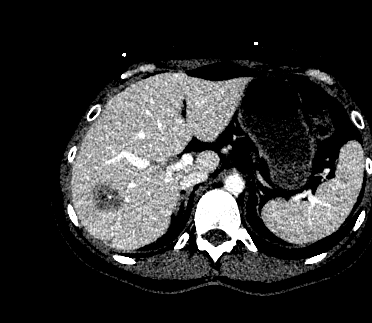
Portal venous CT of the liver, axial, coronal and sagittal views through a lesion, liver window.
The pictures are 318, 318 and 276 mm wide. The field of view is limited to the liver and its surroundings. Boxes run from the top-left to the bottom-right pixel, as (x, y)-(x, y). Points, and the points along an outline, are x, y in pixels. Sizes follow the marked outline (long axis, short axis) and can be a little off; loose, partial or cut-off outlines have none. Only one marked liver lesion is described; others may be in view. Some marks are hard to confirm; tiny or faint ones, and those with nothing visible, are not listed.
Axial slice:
A hypoattenuating lesion is seen in the right hepatic lobe; it measures about 29 x 23 mm on this slice. It is hypoattenuating to the liver parenchyma by about 45 HU (90 versus 135 HU). Its edge follows (98, 183) (108, 184) (118, 191) (122, 198) (122, 203) (118, 209) (103, 210) (97, 208) (94, 205) (91, 199) (91, 191) (92, 188).
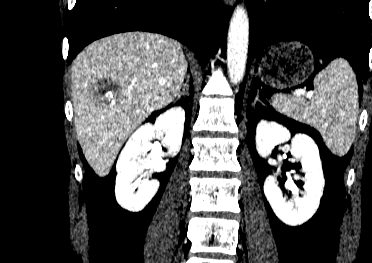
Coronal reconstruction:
28 x 23 mm. Its outline runs through (106, 77) (113, 79) (121, 88) (121, 91) (120, 94) (110, 103) (107, 104) (98, 103) (94, 101) (91, 97) (90, 94) (91, 87) (98, 79).
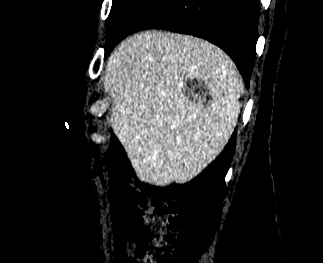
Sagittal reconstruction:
29 x 22 mm. Outline: (192, 77) (200, 78) (207, 84) (211, 95) (211, 100) (207, 105) (194, 103) (188, 100) (184, 95) (183, 91) (184, 83) (187, 78).
Summary: The lesion is 2.8 x 2.5 x 2.5 cm in extent (transverse x anteroposterior x craniocaudal), about 8.1 mL.